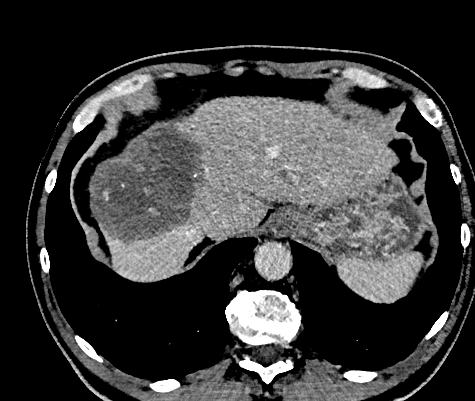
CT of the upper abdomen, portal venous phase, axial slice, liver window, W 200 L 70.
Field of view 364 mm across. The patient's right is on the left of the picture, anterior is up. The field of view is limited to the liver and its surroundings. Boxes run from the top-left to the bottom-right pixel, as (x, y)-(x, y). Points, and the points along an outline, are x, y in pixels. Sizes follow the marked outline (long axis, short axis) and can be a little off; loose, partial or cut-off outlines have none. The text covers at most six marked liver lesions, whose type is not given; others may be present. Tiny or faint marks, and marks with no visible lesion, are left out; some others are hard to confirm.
- Findings: This slice shows at least two marked liver lesions. (1) Hypoattenuating, poorly enhancing lesion, 99 x 71 mm, mostly in the right hepatic lobe, subcapsular, within (91, 126)-(203, 243). (2) Hypoattenuating focal lesion, in the left liver lobe, at (283, 173).
- Appearance: Lesion 1 measures about 45 HU against about 90 HU in the liver around it.
- Impression: Multiple liver lesions in both lobes, up to 9.9 cm here.